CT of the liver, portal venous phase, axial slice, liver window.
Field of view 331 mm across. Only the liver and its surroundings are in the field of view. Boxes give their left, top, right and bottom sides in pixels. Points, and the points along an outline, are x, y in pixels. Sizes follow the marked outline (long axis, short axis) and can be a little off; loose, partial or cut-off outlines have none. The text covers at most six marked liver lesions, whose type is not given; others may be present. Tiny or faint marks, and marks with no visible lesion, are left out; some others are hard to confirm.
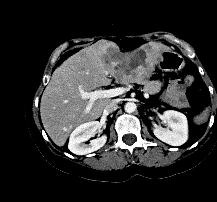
On this image: There is a large hypoattenuating lesion mostly in the left hepatic lobe. It is hypoattenuating to the liver parenchyma by about 30 HU (60 versus 90 HU). It could be a cluster of lesions or two adjacent lesions that have merged. It lies at (124, 63).
Summary: Large hypoattenuating lesion mostly in the left hepatic lobe.